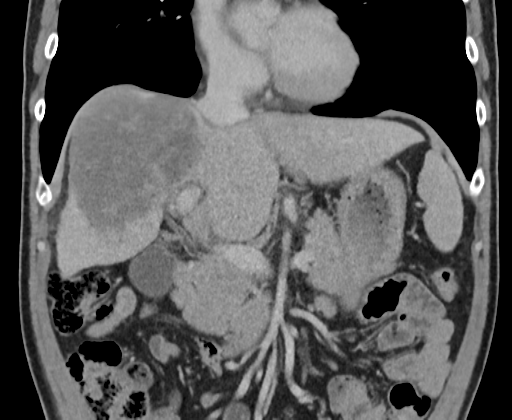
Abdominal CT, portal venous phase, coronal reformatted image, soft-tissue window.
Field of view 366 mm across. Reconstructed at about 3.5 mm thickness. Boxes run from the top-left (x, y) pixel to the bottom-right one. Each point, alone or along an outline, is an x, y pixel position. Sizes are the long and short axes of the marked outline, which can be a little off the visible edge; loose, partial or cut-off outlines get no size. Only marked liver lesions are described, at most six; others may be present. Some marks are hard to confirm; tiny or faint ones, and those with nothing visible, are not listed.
FINDINGS: There is an ovoid hypoattenuating, poorly enhancing mass in the right hepatic lobe, measuring about 116 by 88 mm. It measures about 45 HU against about 95 HU in the liver around it. Location on the image: (71, 85) to (200, 240).
Impression: Ovoid hypoattenuating, poorly enhancing mass in the right hepatic lobe, up to 11.6 cm here.